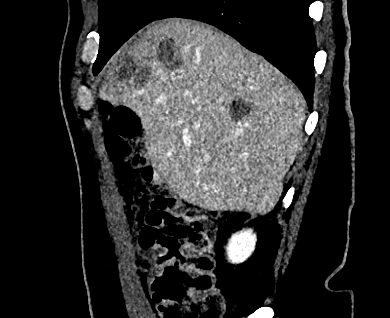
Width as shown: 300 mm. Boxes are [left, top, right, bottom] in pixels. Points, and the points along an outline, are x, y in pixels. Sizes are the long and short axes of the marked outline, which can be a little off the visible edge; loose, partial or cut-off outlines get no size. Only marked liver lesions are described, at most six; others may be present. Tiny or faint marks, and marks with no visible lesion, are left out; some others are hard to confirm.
CT of the liver, portal venous phase, sagittal reformat, narrow liver window (level 100, width 200 HU).
On this image: There are three marked areas on this plane; they are parts of two liver lesions. (1a) 3.2 x 2.9 cm round hypoattenuating part in the right liver lobe, anteriorly, within [109, 51, 150, 88]. (1b) 2.5 x 1.9 cm oval hypoattenuating part in the right liver lobe, within [156, 38, 182, 70]. (2) 1.8 x 1.6 cm rounded poorly enhancing, hypoattenuating focal lesion in the right liver lobe, within [230, 97, 251, 120]. Part 1a measures about 70 HU against about 105 HU in the liver around it.
Impression: Multiple liver lesions in the right lobe, up to 3.2 cm here. All are hypoattenuating to the liver.